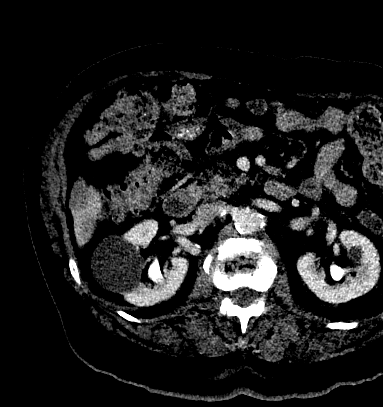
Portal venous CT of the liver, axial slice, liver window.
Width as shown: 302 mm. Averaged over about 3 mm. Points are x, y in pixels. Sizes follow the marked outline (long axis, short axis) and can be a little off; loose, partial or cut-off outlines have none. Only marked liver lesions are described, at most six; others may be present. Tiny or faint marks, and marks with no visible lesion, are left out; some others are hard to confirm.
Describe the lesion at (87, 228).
Hypoattenuating lesion in the right lobe, abutting the liver capsule. It is larger on the slices above. It measures about 65 HU against about 90 HU in the liver around it.
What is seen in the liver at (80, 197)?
Poorly enhancing, hypoattenuating lesion in the right liver lobe. It is larger on the slices above. It measures about 55 HU against about 85 HU in the liver around it.